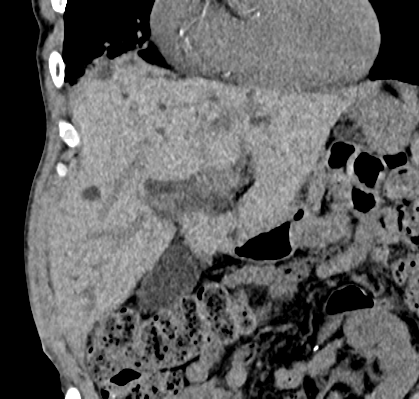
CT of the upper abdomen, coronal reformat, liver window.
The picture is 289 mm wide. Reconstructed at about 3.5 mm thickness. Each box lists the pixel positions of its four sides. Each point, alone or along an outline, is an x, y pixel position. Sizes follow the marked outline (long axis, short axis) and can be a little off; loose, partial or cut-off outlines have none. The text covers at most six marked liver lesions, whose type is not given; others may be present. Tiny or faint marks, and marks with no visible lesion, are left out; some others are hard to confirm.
Findings: At least two marked liver lesions are seen on this plane. (1) Hypoattenuating lesion, 1.6 x 1.3 cm, in the right hepatic lobe, within left=95, top=61, right=113, bottom=80. (2) Rounded hypoattenuating lesion, 1.3 x 1.1 cm, in the right lobe, within left=82, top=186, right=100, bottom=201. Lesion 1 is hypoattenuating to the liver parenchyma by about 35 HU (20 versus 55 HU).
Summary: Multiple liver lesions in the right lobe, up to 1.6 cm here.